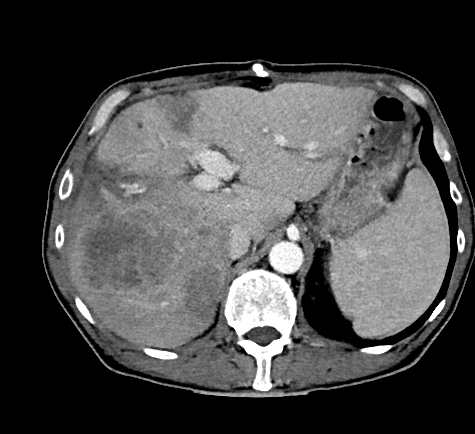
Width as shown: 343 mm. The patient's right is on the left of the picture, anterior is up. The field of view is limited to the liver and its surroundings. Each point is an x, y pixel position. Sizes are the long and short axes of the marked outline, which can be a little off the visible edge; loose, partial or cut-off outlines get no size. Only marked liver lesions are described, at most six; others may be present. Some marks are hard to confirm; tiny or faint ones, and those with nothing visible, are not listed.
Liver CT, axial slice, narrow liver window (level 70, width 200 HU).
Findings: This slice shows at least four marked areas, which belong to at least three liver lesions. (1a) Large hypoattenuating part in the right hepatic lobe, at (138, 250). (1b) 40 x 30 mm slightly hypoattenuating part mostly in the right hepatic lobe, at (203, 289). (2) 35 x 29 mm round hypoattenuating lesion in the liver, at (180, 107). (3) 4 mm hypoattenuating lesion in the liver, at (139, 125). Lesion 3 is too small to characterize. Part 1a measures about 55 HU against about 75 HU in the liver around it. Its outline is notched, as when neighboring lesions touch.
IMPRESSION: Multiple liver lesions. All are hypoattenuating to the liver.